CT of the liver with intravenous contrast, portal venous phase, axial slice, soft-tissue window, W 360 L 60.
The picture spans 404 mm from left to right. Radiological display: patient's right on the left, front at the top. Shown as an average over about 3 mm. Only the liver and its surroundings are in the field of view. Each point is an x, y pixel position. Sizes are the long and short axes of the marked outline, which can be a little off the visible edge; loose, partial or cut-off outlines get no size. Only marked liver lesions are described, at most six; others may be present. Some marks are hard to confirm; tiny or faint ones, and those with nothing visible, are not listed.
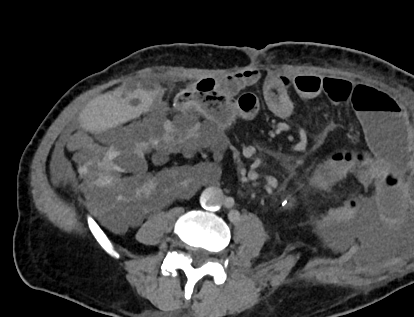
This slice shows three marked areas that join into one lesion outside it. (1a) Hypoattenuating part, in the liver, at (145, 84). This slice passes near its lower end. (1b) Hypoattenuating part, in the liver, at (130, 87). This slice passes near its lower end. (1c) Round hypoattenuating part, in the liver, at (134, 101). It is larger on the slices above. Part 1a is hypoattenuating to the liver parenchyma by about 75 HU (5 versus 80 HU).